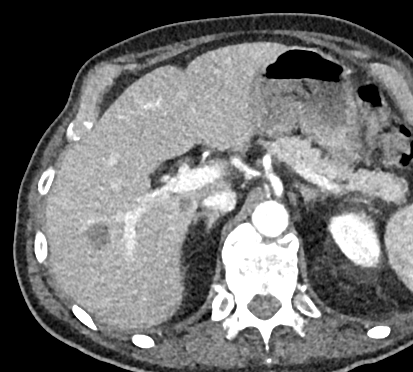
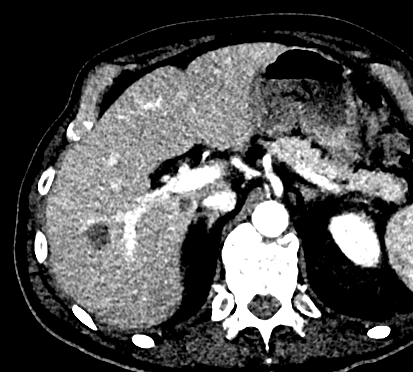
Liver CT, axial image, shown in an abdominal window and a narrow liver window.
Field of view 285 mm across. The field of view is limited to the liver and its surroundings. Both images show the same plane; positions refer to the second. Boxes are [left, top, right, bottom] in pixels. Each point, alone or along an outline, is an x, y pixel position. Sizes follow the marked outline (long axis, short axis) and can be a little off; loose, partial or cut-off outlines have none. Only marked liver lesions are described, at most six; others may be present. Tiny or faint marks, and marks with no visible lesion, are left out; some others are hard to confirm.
This slice shows two marked liver lesions. (1) Round hypoattenuating lesion, 18 x 17 mm, in the right lobe, outline 96,223 105,224 109,234 108,242 100,248 94,247 86,236 87,229. (2) Hypoattenuating lesion, 8 mm, in the right lobe, outline 182,199 186,199 190,202 190,205 185,209 180,208 180,201. Lesion 2 is too small to characterize. Lesion 1 measures about 55 HU against about 120 HU in the liver around it. It is well defined.